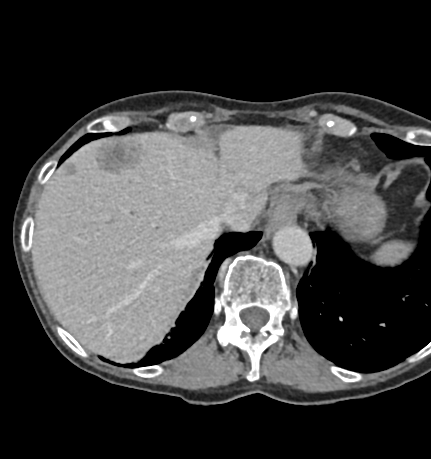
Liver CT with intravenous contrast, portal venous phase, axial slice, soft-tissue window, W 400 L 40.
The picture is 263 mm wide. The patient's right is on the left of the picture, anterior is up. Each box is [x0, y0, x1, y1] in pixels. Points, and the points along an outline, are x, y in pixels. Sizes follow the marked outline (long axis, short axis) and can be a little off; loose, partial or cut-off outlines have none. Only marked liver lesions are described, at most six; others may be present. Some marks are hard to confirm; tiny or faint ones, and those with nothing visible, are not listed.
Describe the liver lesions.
This slice shows at least two marked liver lesions. (1) 30 x 20 mm poorly enhancing, hypoattenuating mass lesion in the right hepatic lobe, within [96, 140, 143, 172]. (2) 7 mm hypoattenuating focal lesion in the right lobe, within [66, 164, 75, 173]. Lesion 2 is too small to characterize.
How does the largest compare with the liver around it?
Lesion 1 is hypoattenuating to the liver parenchyma by about 50 HU (55 versus 105 HU).